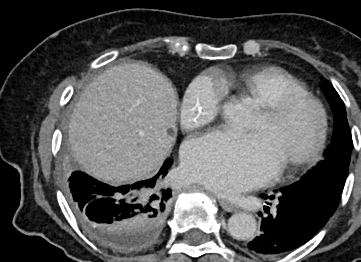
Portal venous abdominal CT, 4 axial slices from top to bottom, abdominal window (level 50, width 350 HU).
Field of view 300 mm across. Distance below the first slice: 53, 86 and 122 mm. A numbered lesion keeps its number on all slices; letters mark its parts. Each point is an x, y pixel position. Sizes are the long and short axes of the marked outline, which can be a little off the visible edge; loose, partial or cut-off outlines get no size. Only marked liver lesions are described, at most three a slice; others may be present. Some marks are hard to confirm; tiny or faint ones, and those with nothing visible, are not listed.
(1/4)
(1) Hypoattenuating lesion in the liver, about 0.7 cm. It is too small to characterize. It lies at (170, 131).
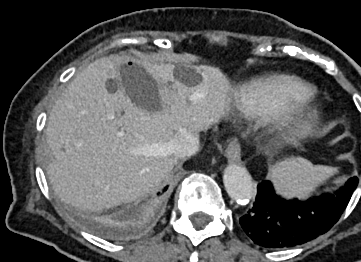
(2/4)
There are at least three marked areas on this slice; they are parts of at least two liver lesions. (2a) 5.0 x 2.7 cm hypoattenuating part in the liver, at (143, 92). (3) Oval hypoattenuating lesion, 2.5 x 1.8 cm, in the left liver lobe, at (186, 74). (2b) Round hypoattenuating part, 1.3 x 1.2 cm, in the liver, at (112, 85). Part 2a measures about 15 HU against about 85 HU in the liver around it. Its margin is well defined.
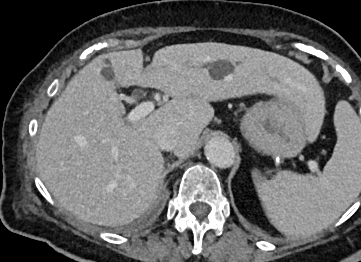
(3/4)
Three focal liver lesions are marked on this slice. (4) Ovoid hypoattenuating lesion, 2.1 x 1.6 cm, in the left liver lobe, at (220, 69). (5) 1.2 x 1.0 cm round hypoattenuating lesion in the liver, at (107, 72). (6) Hypoattenuating focal lesion, 0.5 cm, in the liver, at (107, 61). Lesion 6 is too small to characterize. Lesion 4 is hypoattenuating to the liver parenchyma by about 85 HU (10 versus 95 HU). Its margin is well defined.
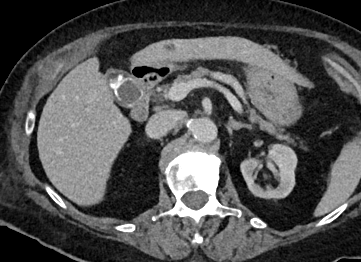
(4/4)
(7) Hypoattenuating lesion in the left liver lobe, about 0.9 x 0.6 cm. At this size it is too small to characterize. Position: (170, 47).
Conclusion: These slices show seven marked liver lesions. The largest is 5.1 x 4.4 x 3.2 cm in extent (transverse x anteroposterior x craniocaudal), about 18 mL.